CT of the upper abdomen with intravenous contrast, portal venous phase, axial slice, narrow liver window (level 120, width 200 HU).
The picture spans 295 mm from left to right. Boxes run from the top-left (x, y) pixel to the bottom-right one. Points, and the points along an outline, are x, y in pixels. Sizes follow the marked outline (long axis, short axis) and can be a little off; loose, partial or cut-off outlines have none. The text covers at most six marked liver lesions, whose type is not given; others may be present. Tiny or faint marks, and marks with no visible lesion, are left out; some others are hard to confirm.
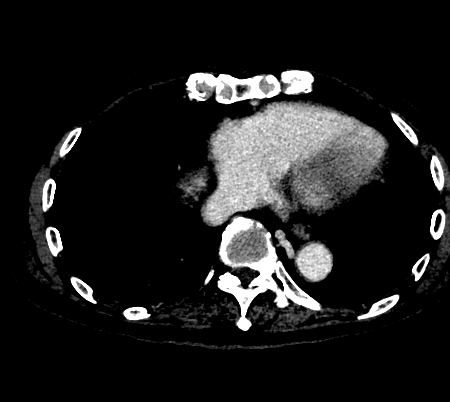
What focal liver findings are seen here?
There is a focal lesion in the liver, subcapsular. This slice passes near its upper end.
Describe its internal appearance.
It enhances only in part.
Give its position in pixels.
Location on the image: (193, 181).